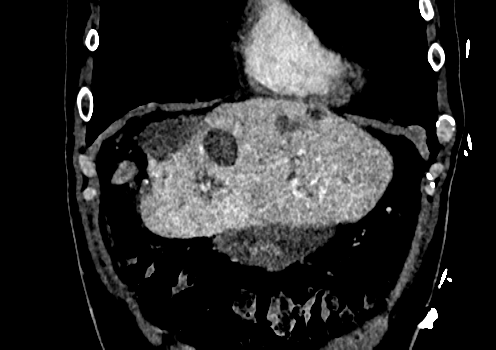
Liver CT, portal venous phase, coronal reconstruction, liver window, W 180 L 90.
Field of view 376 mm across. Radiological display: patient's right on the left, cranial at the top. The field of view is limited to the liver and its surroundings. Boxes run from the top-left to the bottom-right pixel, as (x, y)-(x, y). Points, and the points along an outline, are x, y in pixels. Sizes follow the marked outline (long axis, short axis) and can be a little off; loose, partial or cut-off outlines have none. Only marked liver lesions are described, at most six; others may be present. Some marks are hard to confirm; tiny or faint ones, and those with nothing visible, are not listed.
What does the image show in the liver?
This plane shows at least four marked areas, which belong to at least three liver lesions. (1a) Hypoattenuating, poorly enhancing part in the liver, at (162, 139). (1b) Poorly enhancing, hypoattenuating part, 32 by 23 mm, in the left liver lobe, within (204, 129)-(236, 165). (2) Ovoid poorly enhancing, hypoattenuating focal lesion in the left lobe, at (283, 123). This plane passes near its edge. (3) 14 by 11 mm hypoattenuating lesion in the left hepatic lobe, within (307, 106)-(324, 119).
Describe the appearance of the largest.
Part 1a's attenuation is about 40 HU; the adjacent liver is about 100 HU.